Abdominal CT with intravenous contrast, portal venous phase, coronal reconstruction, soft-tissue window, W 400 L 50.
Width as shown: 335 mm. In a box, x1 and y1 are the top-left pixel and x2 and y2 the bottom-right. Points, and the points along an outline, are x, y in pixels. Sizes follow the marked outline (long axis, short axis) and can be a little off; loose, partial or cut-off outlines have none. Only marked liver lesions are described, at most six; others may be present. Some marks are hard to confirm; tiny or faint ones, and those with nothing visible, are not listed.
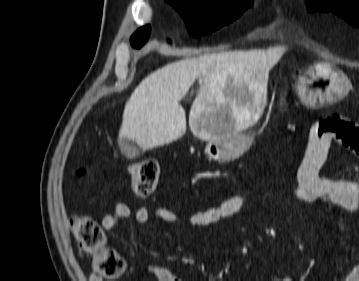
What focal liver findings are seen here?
This plane shows two marked areas that join into one lesion outside it. (1a) Large hypoattenuating part in the left lobe, at (218, 119). (1b) Round hypoattenuating part, 1.1 x 1.0 cm, in the left hepatic lobe, within x1=253 y1=71 x2=263 y2=80.
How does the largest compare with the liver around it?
Part 1a's attenuation is about 70 HU; the adjacent liver is about 120 HU. It shows heterogeneous contrast enhancement, from about 45 to 140 HU. Its outline is notched, as when neighboring lesions touch.